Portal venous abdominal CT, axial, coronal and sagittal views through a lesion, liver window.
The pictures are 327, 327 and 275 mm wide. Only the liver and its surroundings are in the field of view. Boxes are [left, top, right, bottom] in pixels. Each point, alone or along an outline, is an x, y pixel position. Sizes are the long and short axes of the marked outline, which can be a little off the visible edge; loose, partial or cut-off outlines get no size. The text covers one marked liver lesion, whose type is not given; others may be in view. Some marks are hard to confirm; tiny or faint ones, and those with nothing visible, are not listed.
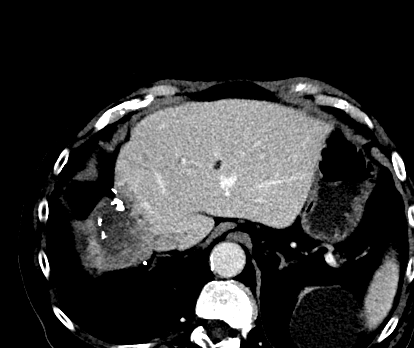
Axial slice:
A heterogeneous lesion is seen in the liver, abutting the liver capsule. It contains markedly hyperattenuating material (over 1000 HU) at (120, 207). Location on the image: (117, 233).
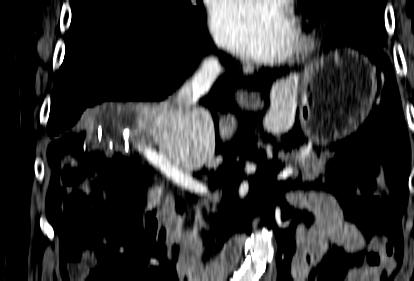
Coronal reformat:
It lies at (113, 121).
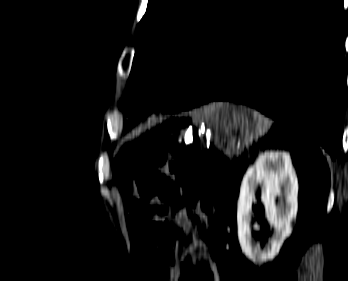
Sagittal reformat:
Location on the image: (223, 121).
Summary: Heterogeneous lesion in the liver.